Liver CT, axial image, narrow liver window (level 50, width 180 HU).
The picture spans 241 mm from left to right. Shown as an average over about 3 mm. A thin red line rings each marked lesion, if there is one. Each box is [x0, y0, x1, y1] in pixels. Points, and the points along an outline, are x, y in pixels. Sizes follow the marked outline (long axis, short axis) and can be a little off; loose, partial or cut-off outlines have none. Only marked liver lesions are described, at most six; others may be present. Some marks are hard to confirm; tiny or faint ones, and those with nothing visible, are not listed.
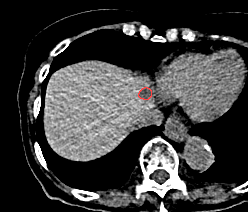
Round hypoattenuating focal lesion in the liver, about 12 by 10 mm. It measures about 25 HU against about 65 HU in the liver around it.